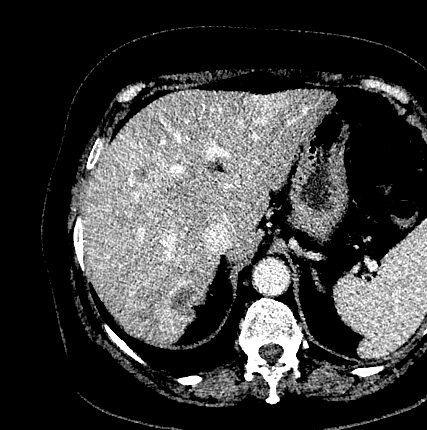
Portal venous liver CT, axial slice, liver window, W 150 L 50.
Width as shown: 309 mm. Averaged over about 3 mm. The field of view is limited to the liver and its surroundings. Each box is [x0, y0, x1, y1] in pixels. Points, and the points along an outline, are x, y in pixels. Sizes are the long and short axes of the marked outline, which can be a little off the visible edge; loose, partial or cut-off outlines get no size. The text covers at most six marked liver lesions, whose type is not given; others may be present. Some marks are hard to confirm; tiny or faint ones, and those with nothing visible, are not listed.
Two focal liver lesions are marked on this slice. (1) Hypoattenuating lesion in the right lobe, toward the back, at (185, 301). (2) Poorly enhancing, hypoattenuating lesion in the right liver lobe, at (142, 172). This slice passes near its lower end. Lesion 1 measures about 45 HU against about 70 HU in the liver around it.